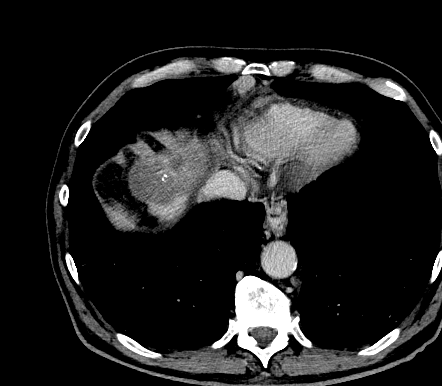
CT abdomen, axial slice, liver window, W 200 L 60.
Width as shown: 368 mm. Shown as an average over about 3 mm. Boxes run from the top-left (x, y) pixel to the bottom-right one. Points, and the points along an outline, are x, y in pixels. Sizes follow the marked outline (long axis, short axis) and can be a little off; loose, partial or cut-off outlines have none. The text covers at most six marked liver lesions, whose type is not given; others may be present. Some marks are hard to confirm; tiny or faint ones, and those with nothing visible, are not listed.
{"findings": "Large faintly hypoattenuating mass mostly in the right hepatic lobe, abutting the liver capsule. It is larger on the slices below.", "appearance": "It is hypoattenuating to the liver parenchyma by about 15 HU (50 versus 65 HU).", "position": "(162, 182).", "impression": "Large faintly hypoattenuating mass mostly in the right hepatic lobe on this slice."}